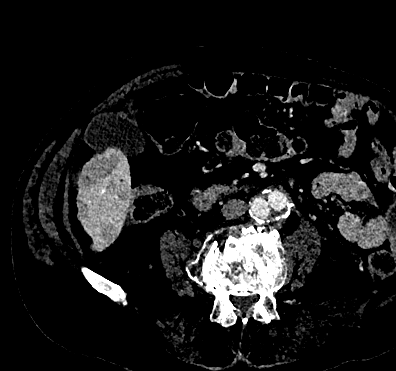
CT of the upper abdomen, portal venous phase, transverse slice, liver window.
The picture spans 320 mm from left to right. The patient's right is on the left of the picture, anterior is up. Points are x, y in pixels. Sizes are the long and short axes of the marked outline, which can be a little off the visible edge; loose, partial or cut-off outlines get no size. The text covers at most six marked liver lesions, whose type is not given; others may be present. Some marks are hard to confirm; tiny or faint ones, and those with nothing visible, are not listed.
- Findings: Three marked liver lesions are seen on this slice. (1) Hypoattenuating mass lesion, in the right liver lobe, at (100, 170). This slice passes near its lower end. (2) 14 by 11 mm hypoattenuating lesion in the right liver lobe, at (108, 233). (3) Hypoattenuating focal lesion, in the right lobe, subcapsular, at (81, 206). This slice passes near its lower end.
- Appearance: Lesion 1 measures about 75 HU against about 100 HU in the liver around it. Its outline is notched, as when neighboring lesions touch.
- Impression: Three liver lesions in the right lobe on this slice. All are hypoattenuating to the liver.